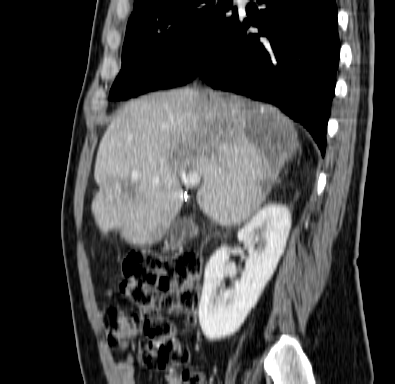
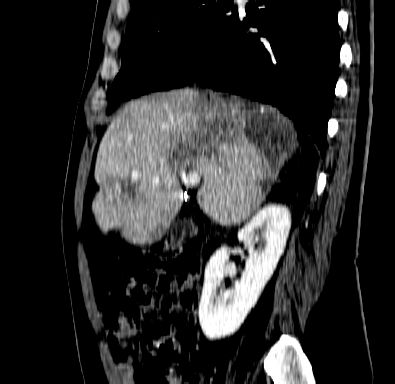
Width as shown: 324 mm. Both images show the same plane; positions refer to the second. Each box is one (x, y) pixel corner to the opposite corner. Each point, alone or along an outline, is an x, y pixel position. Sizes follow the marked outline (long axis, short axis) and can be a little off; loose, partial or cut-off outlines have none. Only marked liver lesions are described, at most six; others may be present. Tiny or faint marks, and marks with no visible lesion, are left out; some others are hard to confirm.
CT of the upper abdomen, sagittal reformatted image, soft-tissue window, then liver window.
Findings: There are at least four marked areas on this plane; they are parts of at least two liver lesions. (1a) Large hypoattenuating part in the liver, at (211, 127). (1b) Hypoattenuating part, 51 x 34 mm, in the right liver lobe, toward the back, outline 252,110 269,113 270,116 275,116 280,122 284,122 289,145 288,151 285,152 277,167 270,164 260,148 252,145 246,139 244,128. (1c) Hypoattenuating part in the right liver lobe, toward the back, subcapsular, at (264, 185). (2) Hypoattenuating lesion in the liver, at (131, 189). Part 1a is hypoattenuating to the liver parenchyma by about 30 HU (70 versus 100 HU). It could be a cluster of lesions or two adjacent lesions that have merged.
Impression: Multiple liver lesions. All are hypoattenuating to the liver.